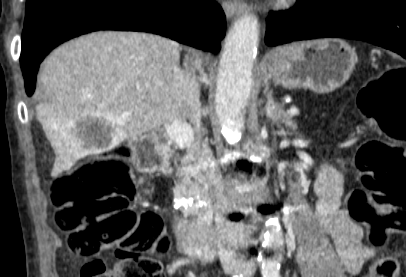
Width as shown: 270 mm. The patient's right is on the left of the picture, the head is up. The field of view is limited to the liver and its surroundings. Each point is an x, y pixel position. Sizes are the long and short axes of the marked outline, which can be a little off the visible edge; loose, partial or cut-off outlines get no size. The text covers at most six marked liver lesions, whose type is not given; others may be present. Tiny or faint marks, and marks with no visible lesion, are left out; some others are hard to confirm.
Portal venous CT of the liver, coronal reformatted image, soft-tissue window.
{"findings": "A hypoattenuating lesion is seen in the right liver lobe; it measures about 2.8 x 2.3 cm on this plane.", "appearance": "It measures about 55 HU against about 140 HU in the liver around it. It is partially enhancing, ranging from about 25 to 85 HU.", "impression": "Hypoattenuating lesion in the right liver lobe, 2.8 cm on this plane."}